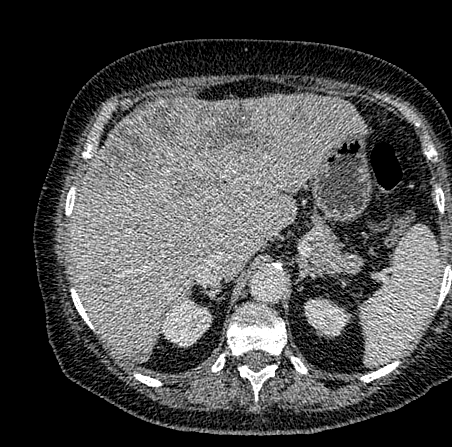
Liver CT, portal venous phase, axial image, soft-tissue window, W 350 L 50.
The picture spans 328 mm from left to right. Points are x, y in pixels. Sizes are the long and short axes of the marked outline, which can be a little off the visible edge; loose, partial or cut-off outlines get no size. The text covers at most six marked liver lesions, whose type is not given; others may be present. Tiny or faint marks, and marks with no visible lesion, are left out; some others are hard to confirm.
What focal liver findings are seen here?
This slice shows five marked areas, which belong to four liver lesions. (1a) Large lobulated hypoattenuating part, mostly in the left hepatic lobe, abutting the liver capsule, at (242, 125). (1b) Hypoattenuating part, mainly in the right lobe, at (124, 159). (2) Hypoattenuating lesion, in the right hepatic lobe, at (103, 278). (3) Hypoattenuating focal lesion, in the liver, at (183, 186). (4) Hypoattenuating focal lesion in the left liver lobe, at (297, 112). This slice passes near its upper end.
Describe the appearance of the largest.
Part 1a is hypoattenuating to the liver parenchyma by about 25 HU (60 versus 85 HU). It could be a cluster of lesions or two adjacent lesions that have merged.